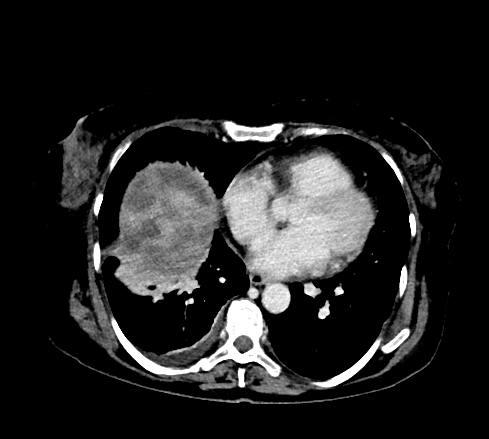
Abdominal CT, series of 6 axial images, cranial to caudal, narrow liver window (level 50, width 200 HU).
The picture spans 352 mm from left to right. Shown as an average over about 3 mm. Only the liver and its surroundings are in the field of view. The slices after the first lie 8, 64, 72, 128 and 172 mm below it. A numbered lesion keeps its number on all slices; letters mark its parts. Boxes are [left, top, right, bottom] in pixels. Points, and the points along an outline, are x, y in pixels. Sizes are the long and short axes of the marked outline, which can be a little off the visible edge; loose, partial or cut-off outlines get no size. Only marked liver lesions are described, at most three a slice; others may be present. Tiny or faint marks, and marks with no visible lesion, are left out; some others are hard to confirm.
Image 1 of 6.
(1) A large hypoattenuating lesion is seen in the liver. It is hypoattenuating to the liver parenchyma by about 25 HU (40 versus 65 HU). It may consist of adjoining lesions. Position: (178, 257).
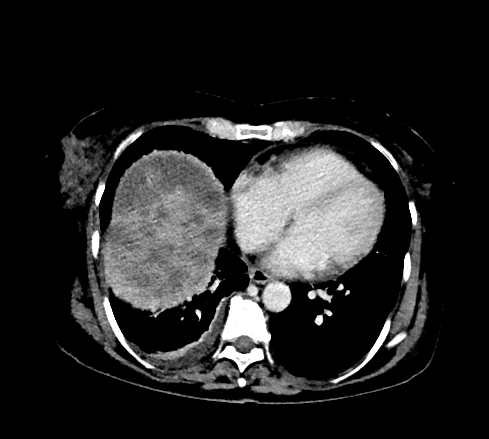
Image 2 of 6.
(1) This slice shows a large hypoattenuating lesion in the liver. It measures about 40 HU against about 65 HU in the liver around it. It may consist of adjoining lesions. It lies at (165, 270).
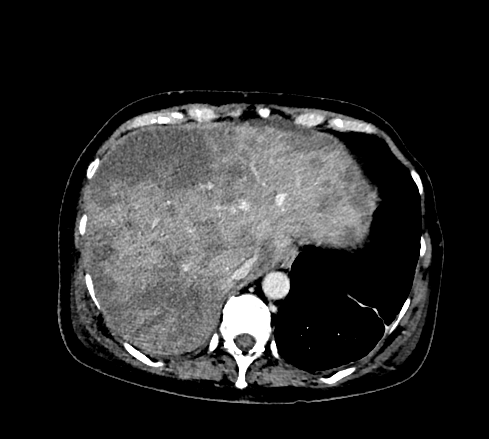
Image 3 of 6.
This slice shows at least five marked areas, which belong to at least three liver lesions. (1a) Large hypoattenuating part mainly in the right lobe, at (164, 313). (1b) Large hypoattenuating part in the liver, at (176, 159). (1c) Large mildly hypoattenuating part in the liver, at (210, 242). Part 1a's attenuation is about 40 HU; the adjacent liver is about 60 HU. It may consist of adjoining lesions.
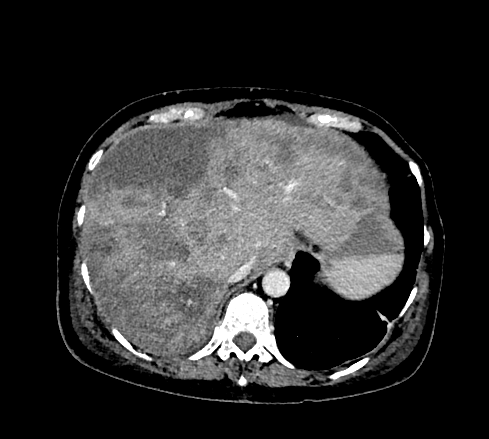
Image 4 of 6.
This slice shows six marked areas, which belong to three liver lesions. (1a) Hypoattenuating part in the liver, 10.8 x 6.1 cm overall, within [90, 125, 226, 205]. (1b) Large hypoattenuating part mainly in the right lobe, at (169, 316). (1c) Large hypoattenuating part mainly in the right lobe, at (159, 242). Part 1a is hypoattenuating to the liver parenchyma by about 30 HU (30 versus 60 HU). It could be a cluster of lesions or two adjacent lesions that have merged.
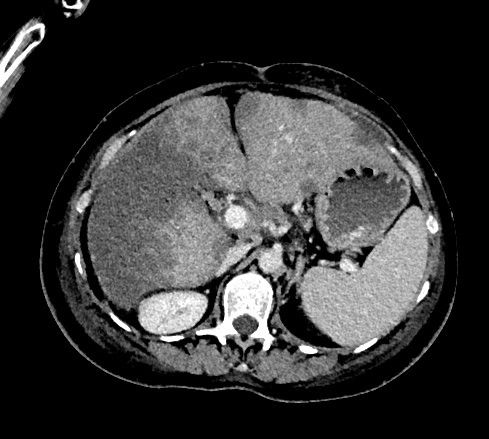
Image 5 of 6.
At least four marked liver lesions are seen on this slice. (1) 13.0 x 6.5 cm hypoattenuating lesion mainly in the right lobe, abutting the liver capsule, within [90, 127, 201, 303]. (2) Hypoattenuating lesion in the left liver lobe, at (364, 137). (3) 1.2 x 1.1 cm round hypoattenuating focal lesion in the left hepatic lobe, within [300, 180, 315, 194]. Lesion 1 measures about 25 HU against about 55 HU in the liver around it.
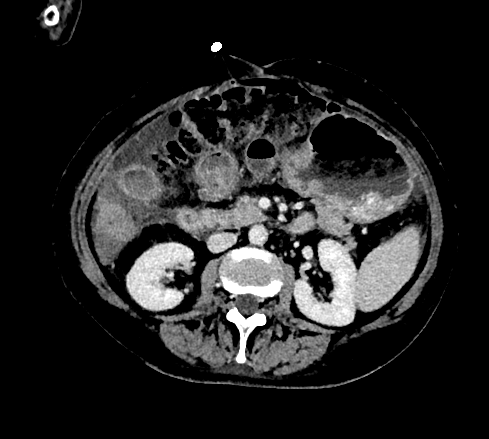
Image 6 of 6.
(1) Lobulated nearly isoattenuating mass lesion in the right hepatic lobe. It is larger on the slices above. Its attenuation is about 40 HU; the adjacent liver is about 45 HU. It may consist of adjoining lesions. It lies at (109, 243).
IMPRESSION: These slices show seven marked liver lesions in both lobes.